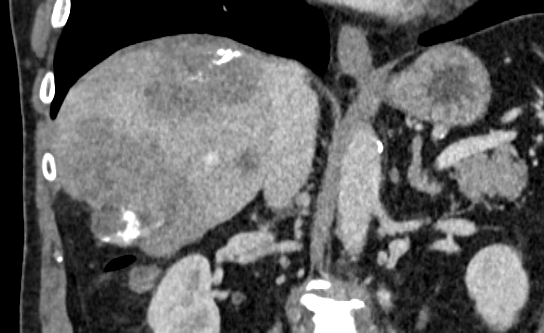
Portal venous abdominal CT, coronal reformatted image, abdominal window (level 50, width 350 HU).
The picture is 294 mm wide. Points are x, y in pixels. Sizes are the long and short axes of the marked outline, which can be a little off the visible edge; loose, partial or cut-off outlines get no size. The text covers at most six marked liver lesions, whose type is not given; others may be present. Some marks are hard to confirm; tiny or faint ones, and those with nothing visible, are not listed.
This plane shows three marked liver lesions. (1) Large hypoattenuating lesion in the right lobe, abutting the liver capsule, at (116, 173). (2) 62 by 45 mm hypoattenuating mass lesion in the right lobe, subcapsular, at (196, 74). (3) 14 by 13 mm rounded hypoattenuating lesion in the right hepatic lobe, at (248, 161). Lesion 1 measures about 65 HU against about 100 HU in the liver around it. It is partially enhancing, ranging from about 35 to 90 HU.